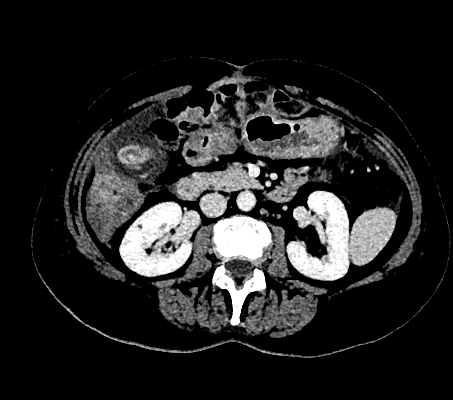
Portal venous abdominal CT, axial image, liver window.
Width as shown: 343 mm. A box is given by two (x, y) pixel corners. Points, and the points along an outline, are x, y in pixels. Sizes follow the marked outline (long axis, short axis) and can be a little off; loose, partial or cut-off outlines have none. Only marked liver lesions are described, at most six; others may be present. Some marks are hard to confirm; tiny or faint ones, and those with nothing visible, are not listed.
- Findings: This slice shows a faintly hypoattenuating mass in the right liver lobe, subcapsular. It is larger on the slices above.
- Appearance: It is hypoattenuating to the liver parenchyma by about 10 HU (45 versus 55 HU).
- Position: (122, 203).
- Impression: Faintly hypoattenuating mass in the right liver lobe.